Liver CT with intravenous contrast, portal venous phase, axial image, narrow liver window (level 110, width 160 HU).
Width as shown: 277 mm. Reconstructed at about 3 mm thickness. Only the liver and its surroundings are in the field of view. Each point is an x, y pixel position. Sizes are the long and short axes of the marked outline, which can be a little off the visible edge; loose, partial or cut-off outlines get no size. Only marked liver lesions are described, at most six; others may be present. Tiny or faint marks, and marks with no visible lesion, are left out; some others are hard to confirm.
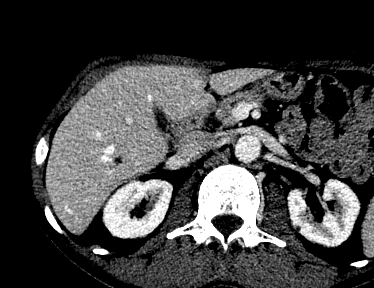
Two focal liver lesions are marked on this slice. (1) Hypoattenuating focal lesion, in the left hepatic lobe, at (205, 73). (2) Hypoattenuating focal lesion, 6 mm, in the right lobe, at (117, 160). At this size, lesion 2 is too small to characterize.